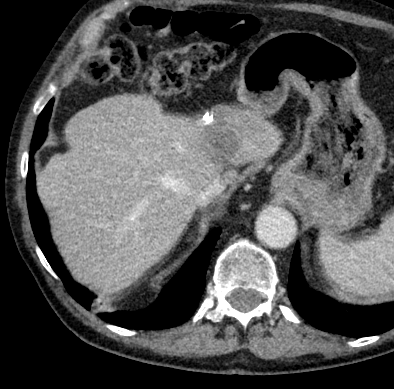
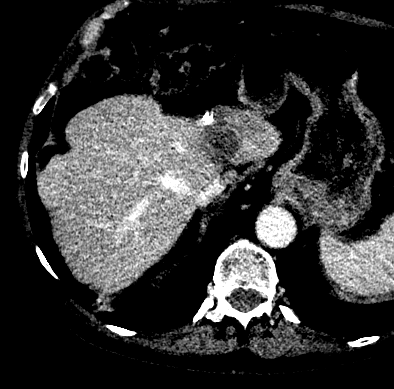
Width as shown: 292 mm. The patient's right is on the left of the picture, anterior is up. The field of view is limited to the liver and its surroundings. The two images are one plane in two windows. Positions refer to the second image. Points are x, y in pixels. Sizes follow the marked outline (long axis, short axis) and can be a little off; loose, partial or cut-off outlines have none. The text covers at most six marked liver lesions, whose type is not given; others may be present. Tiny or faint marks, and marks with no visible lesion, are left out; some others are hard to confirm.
CT of the liver with intravenous contrast, portal venous phase, transverse slice, shown in an abdominal window and a narrow liver window.
On this image: Rounded poorly enhancing, hypoattenuating mass lesion mostly in the left hepatic lobe, about 36 by 32 mm. It is hypoattenuating to the liver parenchyma by about 45 HU (55 versus 100 HU).
Conclusion: Rounded poorly enhancing, hypoattenuating mass lesion, 3.6 cm, mostly in the left hepatic lobe.